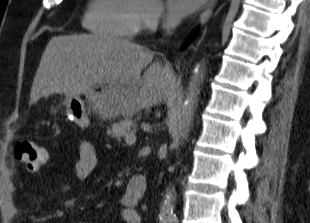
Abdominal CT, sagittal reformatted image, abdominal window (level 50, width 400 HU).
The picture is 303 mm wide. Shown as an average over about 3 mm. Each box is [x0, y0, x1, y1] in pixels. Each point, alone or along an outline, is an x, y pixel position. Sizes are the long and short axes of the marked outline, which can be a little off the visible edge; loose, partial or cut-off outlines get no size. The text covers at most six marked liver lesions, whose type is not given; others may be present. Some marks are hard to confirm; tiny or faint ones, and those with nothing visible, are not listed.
This plane shows a lesion in the left liver lobe. Position: (118, 94).